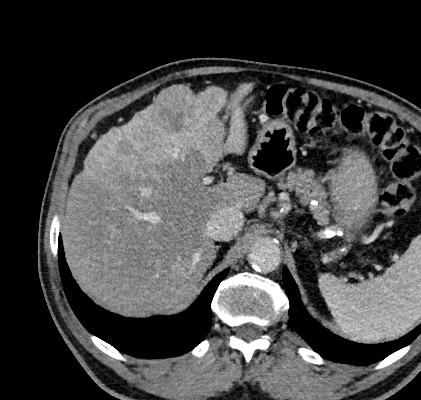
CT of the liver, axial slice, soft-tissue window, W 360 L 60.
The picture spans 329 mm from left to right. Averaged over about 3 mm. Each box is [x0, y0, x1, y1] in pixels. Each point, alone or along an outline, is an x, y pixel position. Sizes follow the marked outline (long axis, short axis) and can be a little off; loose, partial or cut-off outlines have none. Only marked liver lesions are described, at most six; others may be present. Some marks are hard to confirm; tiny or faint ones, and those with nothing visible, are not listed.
{"findings": "This slice shows at least two marked areas that join into one lesion outside it. (1a) Large part in the liver, at (173, 109). (1b) Part in the left hepatic lobe, at (214, 130).", "appearance": "Part 1a's outline is notched, as when neighboring lesions touch."}